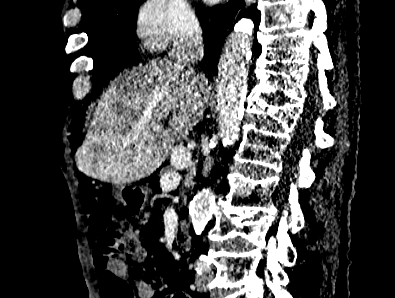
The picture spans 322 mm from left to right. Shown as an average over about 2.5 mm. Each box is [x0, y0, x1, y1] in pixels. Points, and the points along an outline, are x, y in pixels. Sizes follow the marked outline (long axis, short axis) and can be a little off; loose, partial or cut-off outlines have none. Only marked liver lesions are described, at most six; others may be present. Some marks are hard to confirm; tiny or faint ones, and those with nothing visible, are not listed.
Portal venous liver CT, sagittal reformatted image, liver window, W 160 L 90.
There is a large hypoattenuating mass lesion in the left liver lobe. Its attenuation is about 90 HU; the adjacent liver is about 110 HU. Location on the image: (130, 93).